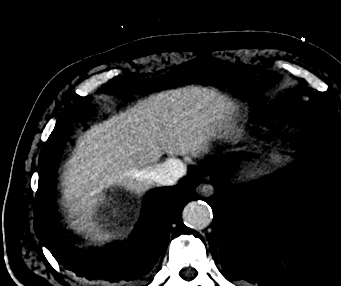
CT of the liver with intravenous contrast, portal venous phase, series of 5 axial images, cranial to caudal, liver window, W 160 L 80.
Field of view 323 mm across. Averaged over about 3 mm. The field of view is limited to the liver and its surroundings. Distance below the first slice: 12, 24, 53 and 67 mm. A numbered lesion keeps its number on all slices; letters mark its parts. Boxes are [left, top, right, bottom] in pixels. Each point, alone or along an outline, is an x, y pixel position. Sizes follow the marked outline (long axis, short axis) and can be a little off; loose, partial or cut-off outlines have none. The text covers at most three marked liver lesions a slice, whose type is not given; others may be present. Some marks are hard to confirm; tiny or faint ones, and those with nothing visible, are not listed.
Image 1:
(1) This slice shows a hypoattenuating mass in the right hepatic lobe, toward the back, subcapsular, about 51 x 48 mm. Its attenuation is about 30 HU; the adjacent liver is about 90 HU. Position: [92, 186, 140, 236].
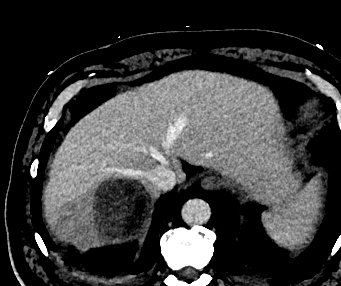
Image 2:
(1) This slice shows a rounded hypoattenuating lesion mainly in the right lobe, subcapsular, about 68 x 62 mm. It is hypoattenuating to the liver parenchyma by about 60 HU (25 versus 85 HU). Location on the image: [90, 178, 152, 242].
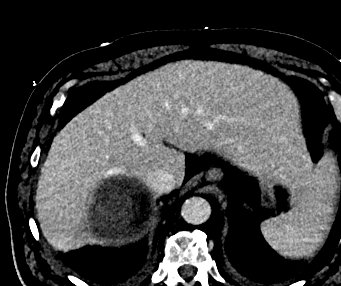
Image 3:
(1) A round hypoattenuating mass lesion is seen mostly in the right hepatic lobe; it measures about 75 x 66 mm on this slice. It is hypoattenuating to the liver parenchyma by about 60 HU (30 versus 90 HU). Position: [83, 175, 154, 244].
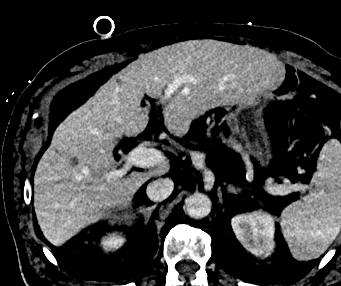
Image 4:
Three marked liver lesions are seen on this slice. (1) Hypoattenuating, poorly enhancing lesion, in the right hepatic lobe, toward the back, at (122, 212). It is larger on the slices above. (2) Hypoattenuating focal lesion, 9 mm, in the right hepatic lobe, within [70, 157, 78, 165]. (3) 6 mm hypoattenuating focal lesion in the liver, within [116, 78, 121, 84]. Lesions 2 and 3 are too small to characterize. Lesion 1 is hypoattenuating to the liver parenchyma by about 40 HU (45 versus 85 HU).
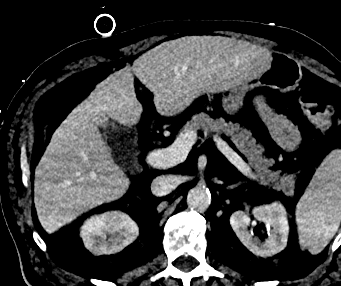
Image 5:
No liver lesion is outlined on this slice.
Conclusion: The scan holds three marked liver lesions.